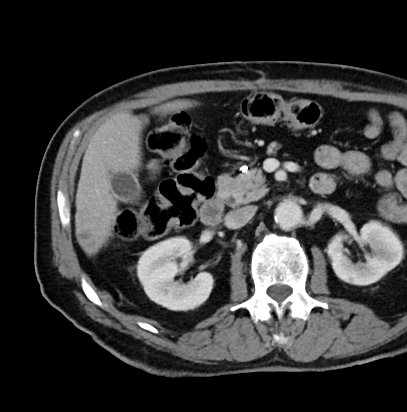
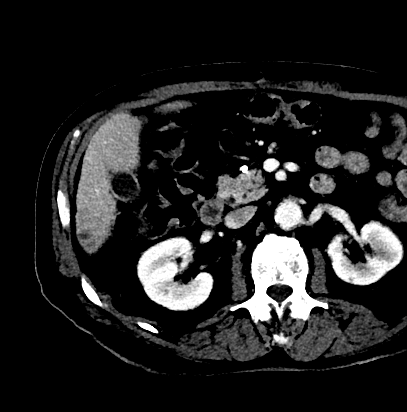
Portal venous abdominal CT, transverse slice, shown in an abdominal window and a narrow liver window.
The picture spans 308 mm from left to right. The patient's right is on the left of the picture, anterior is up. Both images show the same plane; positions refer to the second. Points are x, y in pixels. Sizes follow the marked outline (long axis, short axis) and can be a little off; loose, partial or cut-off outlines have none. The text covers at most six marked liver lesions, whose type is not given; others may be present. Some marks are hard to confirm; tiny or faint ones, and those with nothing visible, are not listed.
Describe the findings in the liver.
A hypoattenuating lesion is seen in the right hepatic lobe. It is larger on the slices above.
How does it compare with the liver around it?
It measures about 40 HU against about 80 HU in the liver around it.
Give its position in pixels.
Location on the image: (85, 237).